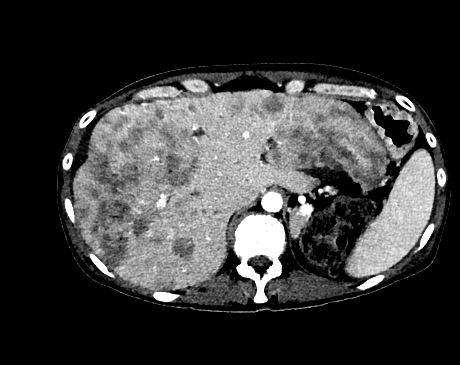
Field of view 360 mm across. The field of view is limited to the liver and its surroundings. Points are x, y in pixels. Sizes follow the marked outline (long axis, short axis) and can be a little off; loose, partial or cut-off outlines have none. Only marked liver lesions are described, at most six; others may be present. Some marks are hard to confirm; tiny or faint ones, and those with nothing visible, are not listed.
CT abdomen, axial image, liver window, W 150 L 80.
Description: This slice shows nine marked areas, which belong to seven liver lesions. (1a) Large lobulated hypoattenuating part, mainly in the right lobe, at (129, 160). (2) Large hypoattenuating lesion mostly in the left hepatic lobe, at (317, 146). (3) Rounded hypoattenuating focal lesion, 1.9 x 1.7 cm, in the right liver lobe, posteriorly, at (183, 247). (4) Round hypoattenuating lesion, 1.8 x 1.6 cm, in the left liver lobe, at (272, 104). (5) Faintly hypoattenuating lesion in the right lobe, at (178, 205). (1b) Hypoattenuating part, in the right liver lobe, posteriorly, at (157, 238). Part 1a's attenuation is about 85 HU; the adjacent liver is about 105 HU. Its attenuation is heterogeneous, from about 50 to 110 HU. It could be a cluster of lesions or two adjacent lesions that have merged.
Impression: Multiple liver lesions in both lobes. All are hypoattenuating to the liver.